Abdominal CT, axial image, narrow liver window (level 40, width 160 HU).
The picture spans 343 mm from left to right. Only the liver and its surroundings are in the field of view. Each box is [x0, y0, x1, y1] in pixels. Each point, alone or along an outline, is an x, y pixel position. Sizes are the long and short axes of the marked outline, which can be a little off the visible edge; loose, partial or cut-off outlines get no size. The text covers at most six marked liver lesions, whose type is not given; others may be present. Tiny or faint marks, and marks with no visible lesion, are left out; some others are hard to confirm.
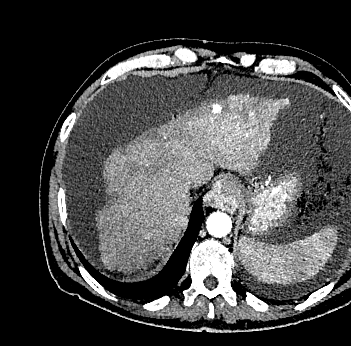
Findings: A hyperattenuating lesion is seen in the left hepatic lobe. It is larger on the slices below. It lies at (216, 107).
Impression: Hyperattenuating lesion in the left hepatic lobe.